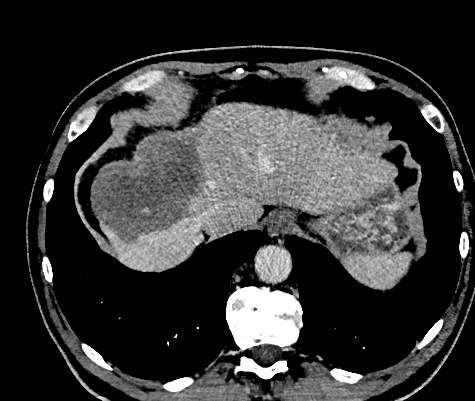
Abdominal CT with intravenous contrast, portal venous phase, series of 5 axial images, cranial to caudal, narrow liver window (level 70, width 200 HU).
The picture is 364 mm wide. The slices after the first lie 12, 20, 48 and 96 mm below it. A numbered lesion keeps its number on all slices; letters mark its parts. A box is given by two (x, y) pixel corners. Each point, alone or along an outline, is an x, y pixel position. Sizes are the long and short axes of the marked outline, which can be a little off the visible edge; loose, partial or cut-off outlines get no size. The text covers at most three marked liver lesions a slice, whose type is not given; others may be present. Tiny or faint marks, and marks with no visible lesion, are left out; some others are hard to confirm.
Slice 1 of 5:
(1) There is a hypoattenuating, poorly enhancing mass lesion mostly in the right hepatic lobe, measuring about 9.5 x 6.2 cm. Its attenuation is about 50 HU; the adjacent liver is about 95 HU. Location on the image: (92, 136)-(203, 243).
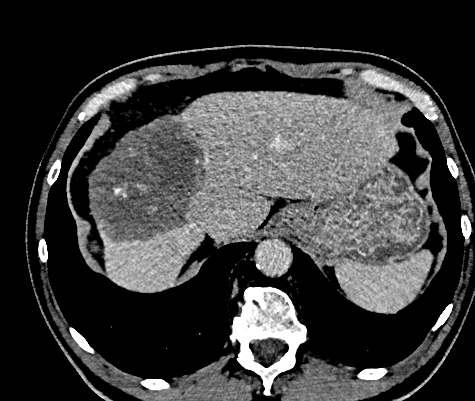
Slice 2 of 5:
(1) An ovoid hypoattenuating, poorly enhancing mass lesion is seen mostly in the right hepatic lobe, abutting the liver capsule; it measures about 10.5 x 7.9 cm on this slice. It measures about 45 HU against about 90 HU in the liver around it. It lies within (90, 120)-(203, 241).
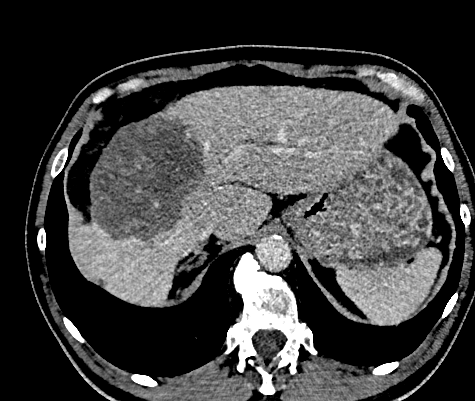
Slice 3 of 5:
(1) There is a hypoattenuating, poorly enhancing lesion mainly in the right lobe, subcapsular, measuring about 10.4 x 7.5 cm. It measures about 40 HU against about 90 HU in the liver around it. Its bounding box is (91, 117)-(203, 240).
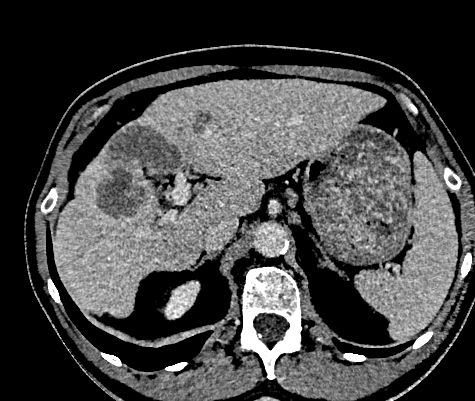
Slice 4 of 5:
This slice shows two marked areas that join into one lesion outside it. (1a) Lobulated hypoattenuating, poorly enhancing part, 7.6 x 5.0 cm overall, mainly in the right lobe, within (96, 125)-(182, 216). (1b) 1.8 x 1.3 cm ovoid hypoattenuating, poorly enhancing part in the liver, within (194, 110)-(211, 131). Part 1a measures about 45 HU against about 90 HU in the liver around it. Its outline is notched, as when neighboring lesions touch.
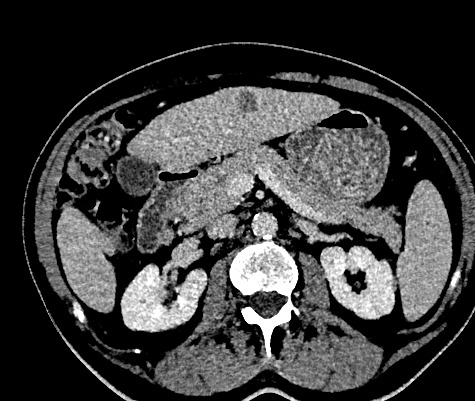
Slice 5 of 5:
(2) An oval hypoattenuating, poorly enhancing lesion is seen in the left liver lobe; it measures about 1.8 x 1.4 cm on this slice. It measures about 50 HU against about 95 HU in the liver around it. Location on the image: (238, 90)-(256, 111).
Conclusion: These slices show two marked liver lesions in both lobes. The largest has a longest axial diameter of 106 mm over all slices, spans 94 mm from top to bottom and holds about 320 mL.